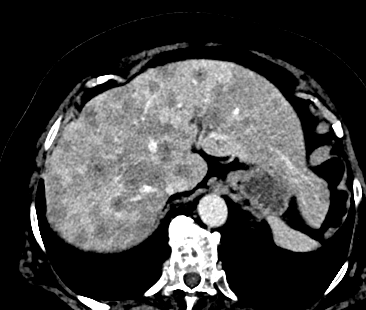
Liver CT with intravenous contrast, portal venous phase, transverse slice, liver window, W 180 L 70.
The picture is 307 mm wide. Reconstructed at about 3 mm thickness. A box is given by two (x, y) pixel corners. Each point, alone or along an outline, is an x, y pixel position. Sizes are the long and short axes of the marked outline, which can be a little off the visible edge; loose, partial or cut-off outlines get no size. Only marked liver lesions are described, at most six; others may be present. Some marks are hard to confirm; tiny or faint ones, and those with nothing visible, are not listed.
{"findings": "This slice shows at least eight marked areas, which belong to at least five liver lesions. (1a) Large part in the liver, at (119, 107). (1b) Large slightly hypoattenuating part in the right liver lobe, at (101, 230). (2) 17 x 16 mm hypoattenuating lesion in the right hepatic lobe, within (87, 158)-(105, 176). (1c) Rounded hypoattenuating part, 14 x 13 mm, in the left liver lobe, within (193, 68)-(208, 82). (3) Hypoattenuating lesion, in the left liver lobe, subcapsular, at (165, 71). This slice passes near its upper end. (1d) 13 x 12 mm hypoattenuating part in the right lobe, within (111, 197)-(125, 210).", "impression": "Multiple liver lesions in both lobes."}